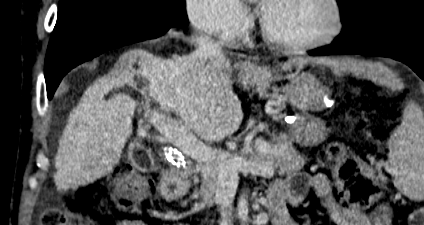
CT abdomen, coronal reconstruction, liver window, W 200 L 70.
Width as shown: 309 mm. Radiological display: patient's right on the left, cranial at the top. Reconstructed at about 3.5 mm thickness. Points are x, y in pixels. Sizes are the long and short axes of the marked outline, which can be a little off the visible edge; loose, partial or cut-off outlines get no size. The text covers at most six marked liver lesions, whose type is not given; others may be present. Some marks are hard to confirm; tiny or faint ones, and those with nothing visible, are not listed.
Hypoattenuating mass lesion in the right lobe. It measures about 80 HU against about 100 HU in the liver around it. It is heterogeneous, ranging from about 40 to 95 HU. Its outline is notched, as when neighboring lesions touch. Position: (129, 64).